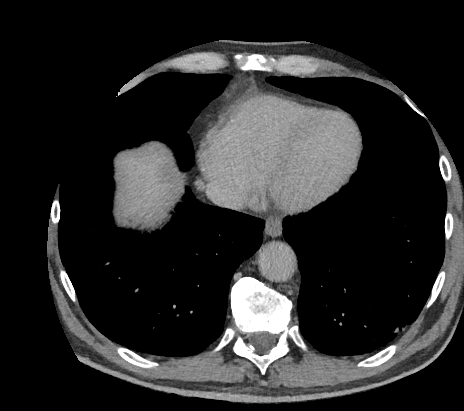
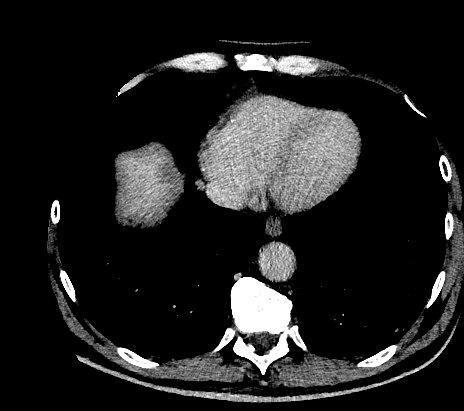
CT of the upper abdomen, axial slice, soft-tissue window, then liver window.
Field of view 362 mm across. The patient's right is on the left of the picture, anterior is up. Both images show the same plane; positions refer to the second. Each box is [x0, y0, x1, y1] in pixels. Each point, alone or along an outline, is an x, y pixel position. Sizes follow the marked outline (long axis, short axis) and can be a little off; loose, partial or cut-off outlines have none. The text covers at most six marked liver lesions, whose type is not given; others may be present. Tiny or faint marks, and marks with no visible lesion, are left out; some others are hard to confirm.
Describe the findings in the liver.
There is a hypoattenuating focal lesion in the liver. This slice passes near its upper end.
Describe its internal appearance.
It is hypoattenuating to the liver parenchyma by about 25 HU (60 versus 85 HU).
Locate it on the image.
Location on the image: (166, 174).